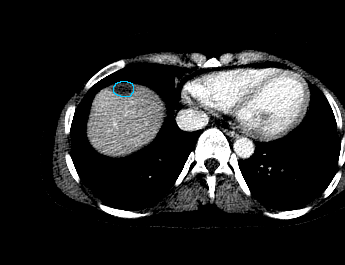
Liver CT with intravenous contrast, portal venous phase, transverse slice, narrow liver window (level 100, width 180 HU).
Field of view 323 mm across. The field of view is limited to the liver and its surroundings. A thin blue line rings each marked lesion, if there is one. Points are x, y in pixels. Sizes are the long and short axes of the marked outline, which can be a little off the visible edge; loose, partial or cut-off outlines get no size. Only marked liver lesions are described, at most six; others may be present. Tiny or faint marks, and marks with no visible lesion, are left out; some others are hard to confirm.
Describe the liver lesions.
An oval hypoattenuating, poorly enhancing lesion is seen in the right liver lobe, anteriorly; it measures about 18 by 13 mm on this slice.
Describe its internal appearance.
It is hypoattenuating to the liver parenchyma by about 80 HU (40 versus 120 HU).